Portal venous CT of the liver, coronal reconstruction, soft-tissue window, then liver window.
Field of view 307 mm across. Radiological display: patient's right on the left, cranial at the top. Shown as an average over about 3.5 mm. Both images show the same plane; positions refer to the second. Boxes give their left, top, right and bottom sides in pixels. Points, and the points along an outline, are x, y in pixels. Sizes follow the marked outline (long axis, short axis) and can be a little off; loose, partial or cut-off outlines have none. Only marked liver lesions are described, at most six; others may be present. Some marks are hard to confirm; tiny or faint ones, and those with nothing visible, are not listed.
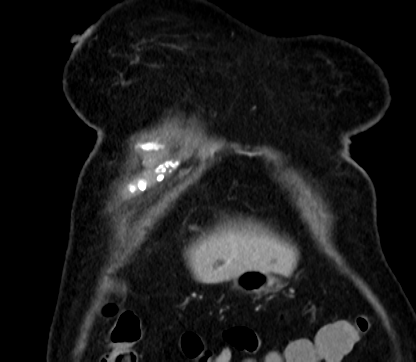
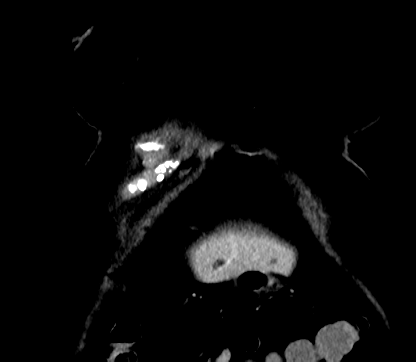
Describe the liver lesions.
This plane shows two marked liver lesions. (1) Hypoattenuating lesion, 0.9 x 0.6 cm, in the left hepatic lobe, outline (217, 259) (222, 259) (224, 263) (220, 266) (215, 267) (214, 263). (2) 0.5 cm hypoattenuating lesion in the left hepatic lobe, within left=270, top=259, right=276, bottom=263. At this size, both are too small to characterize.